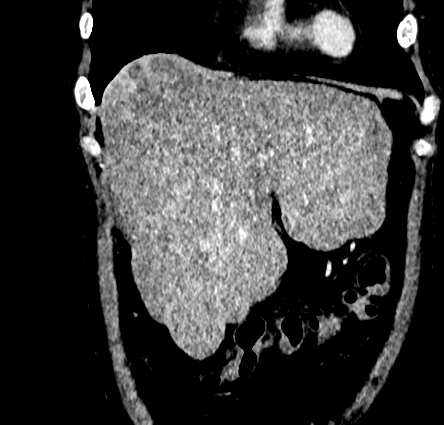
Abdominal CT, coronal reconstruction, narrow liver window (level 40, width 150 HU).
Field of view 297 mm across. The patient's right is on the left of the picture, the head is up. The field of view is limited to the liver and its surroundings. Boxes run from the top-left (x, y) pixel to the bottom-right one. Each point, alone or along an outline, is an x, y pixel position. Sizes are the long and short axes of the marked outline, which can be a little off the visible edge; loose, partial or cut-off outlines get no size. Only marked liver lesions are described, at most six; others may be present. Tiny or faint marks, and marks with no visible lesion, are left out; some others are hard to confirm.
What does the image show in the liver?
A large lobulated nearly isoattenuating lesion is seen in the liver, subcapsular.
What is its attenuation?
Its attenuation is about 45 HU; the adjacent liver is about 50 HU. Its outline is notched, as when neighboring lesions touch.
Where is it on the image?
It lies at (147, 93).